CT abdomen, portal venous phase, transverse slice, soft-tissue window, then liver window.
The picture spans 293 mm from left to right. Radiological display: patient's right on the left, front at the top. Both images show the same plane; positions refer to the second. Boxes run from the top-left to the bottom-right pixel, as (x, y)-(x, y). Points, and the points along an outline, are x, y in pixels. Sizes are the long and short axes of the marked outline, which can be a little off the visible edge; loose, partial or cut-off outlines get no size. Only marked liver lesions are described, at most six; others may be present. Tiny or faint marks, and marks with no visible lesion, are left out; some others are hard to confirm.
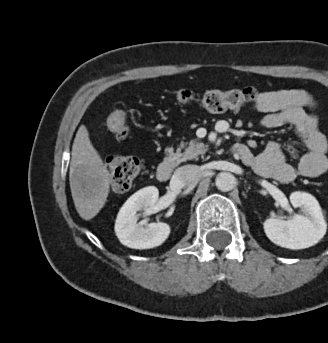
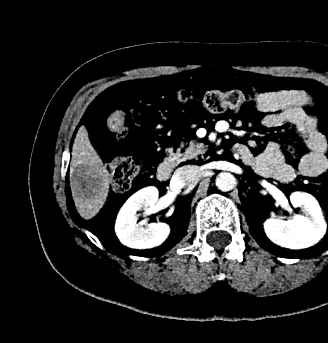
Description: A hypoattenuating lesion is seen in the right lobe, subcapsular; it measures about 32 by 29 mm on this slice. It is hypoattenuating to the liver parenchyma by about 25 HU (50 versus 75 HU). Its outline runs through (81, 164) (87, 164) (93, 167) (101, 176) (102, 179) (101, 189) (96, 195) (91, 198) (81, 198) (76, 196) (72, 188) (71, 184) (72, 170) (74, 167).
Summary: Hypoattenuating lesion, 3.2 cm, in the right lobe.